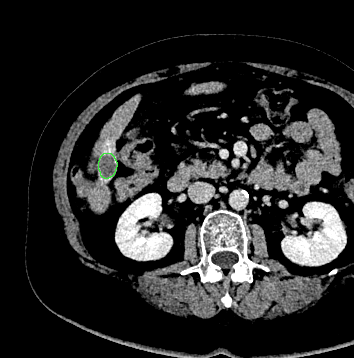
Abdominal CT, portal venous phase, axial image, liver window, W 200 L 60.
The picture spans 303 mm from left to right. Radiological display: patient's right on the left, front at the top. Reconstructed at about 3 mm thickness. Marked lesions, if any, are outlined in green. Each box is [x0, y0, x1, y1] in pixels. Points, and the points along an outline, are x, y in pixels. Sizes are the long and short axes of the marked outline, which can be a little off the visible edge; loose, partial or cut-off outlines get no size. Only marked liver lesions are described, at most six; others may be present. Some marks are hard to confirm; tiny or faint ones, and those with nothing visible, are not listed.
On this image: A hypoattenuating lesion is seen in the right lobe, subcapsular; it measures about 21 x 15 mm on this slice. It is hypoattenuating to the liver parenchyma by about 25 HU (45 versus 70 HU).
IMPRESSION: Hypoattenuating lesion, 2.1 cm, in the right lobe.